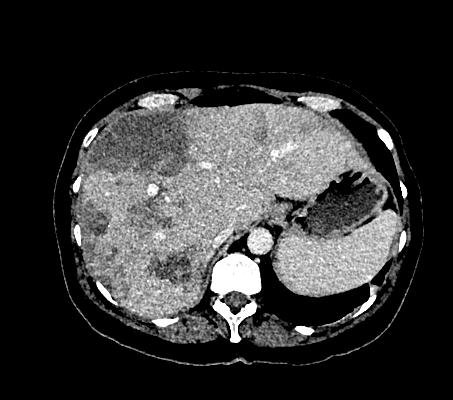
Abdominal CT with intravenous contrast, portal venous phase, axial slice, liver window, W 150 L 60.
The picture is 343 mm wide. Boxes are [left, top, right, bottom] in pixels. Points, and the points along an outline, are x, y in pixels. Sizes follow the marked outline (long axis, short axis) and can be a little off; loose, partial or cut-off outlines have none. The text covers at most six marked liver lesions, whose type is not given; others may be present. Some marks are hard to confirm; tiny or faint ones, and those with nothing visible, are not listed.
{"findings": "This slice shows at least six marked areas, which belong to at least three liver lesions. (1a) Ovoid poorly enhancing, hypoattenuating part, 8.0 x 5.3 cm, in the liver, within [88, 111, 190, 177]. (1b) Hypoattenuating, poorly enhancing part, 4.0 x 2.6 cm, mainly in the right lobe, within [147, 248, 195, 283]. (1c) 2.7 x 2.2 cm hypoattenuating, poorly enhancing part in the right liver lobe, within [80, 202, 108, 236]. (1d) Lobulated hypoattenuating part, mainly in the right lobe, at (149, 211). (2) Hypoattenuating focal lesion in the left lobe, at (260, 134). (3) 0.6 cm hypoattenuating focal lesion in the liver, within [177, 200, 184, 206]. At this size, lesion 3 is too small to characterize.", "appearance": "Part 1a is hypoattenuating to the liver parenchyma by about 35 HU (40 versus 75 HU).", "impression": "Multiple liver lesions in both lobes, up to 8.0 cm here. All are hypoattenuating to the liver."}